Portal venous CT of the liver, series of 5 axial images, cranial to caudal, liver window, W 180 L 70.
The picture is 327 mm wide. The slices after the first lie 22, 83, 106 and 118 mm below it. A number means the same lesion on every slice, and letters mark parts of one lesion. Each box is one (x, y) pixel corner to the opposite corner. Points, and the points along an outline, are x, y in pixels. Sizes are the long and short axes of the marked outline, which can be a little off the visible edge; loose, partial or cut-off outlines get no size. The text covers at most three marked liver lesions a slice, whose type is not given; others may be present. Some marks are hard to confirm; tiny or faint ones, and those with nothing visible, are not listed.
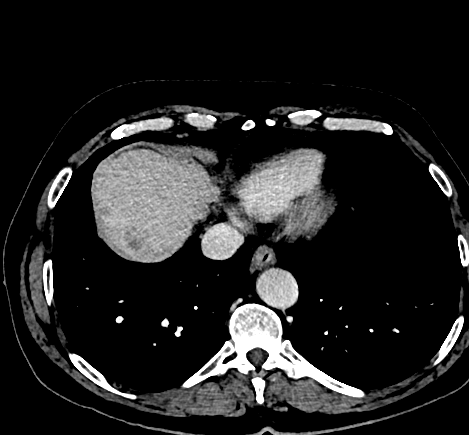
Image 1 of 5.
(1) Hypoattenuating focal lesion in the right hepatic lobe. It measures about 60 HU against about 95 HU in the liver around it. It lies at (134, 243).
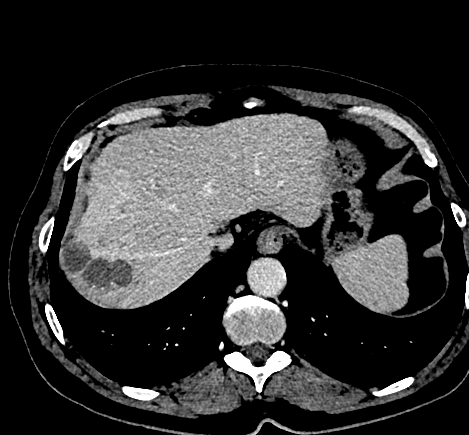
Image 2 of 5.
(2) Lobulated poorly enhancing, hypoattenuating mass lesion in the right hepatic lobe, about 5.3 x 2.3 cm overall. It measures about 40 HU against about 90 HU in the liver around it. Its outline is notched, as when neighboring lesions touch. Its bounding box is (62, 242) to (132, 289).
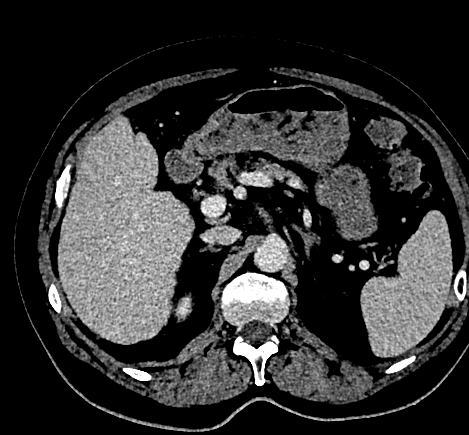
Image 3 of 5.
No focal liver lesion is marked on this slice. The liver measures about 90 HU.
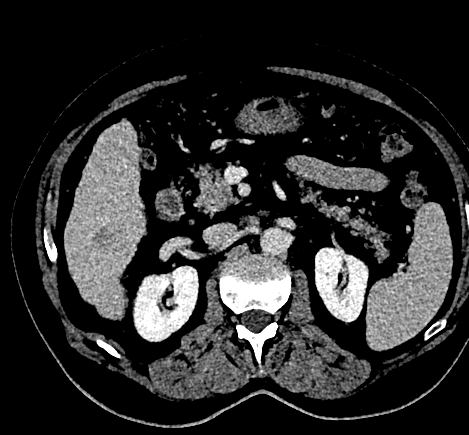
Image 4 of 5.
(3) There is a hypoattenuating lesion in the right lobe, measuring about 1.8 x 1.5 cm. Its attenuation is about 70 HU; the adjacent liver is about 95 HU. Location on the image: (93, 227) to (118, 248).
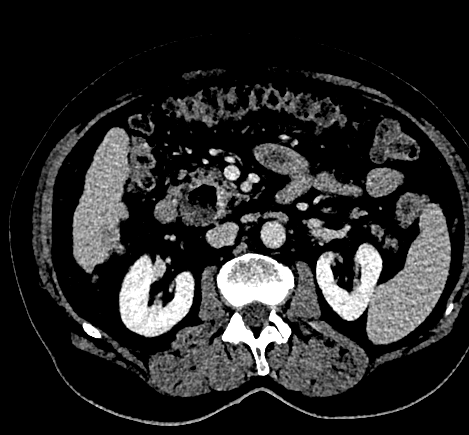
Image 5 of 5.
(3) Rounded hypoattenuating lesion in the right lobe, about 1.2 x 1.0 cm. It is hypoattenuating to the liver parenchyma by about 25 HU (60 versus 85 HU). Location on the image: (101, 227) to (115, 242).
IMPRESSION: These slices show three marked liver lesions in the right lobe. The largest spans 51 mm transverse, 37 mm anteroposterior and 35 mm craniocaudal, volume about 18 mL.